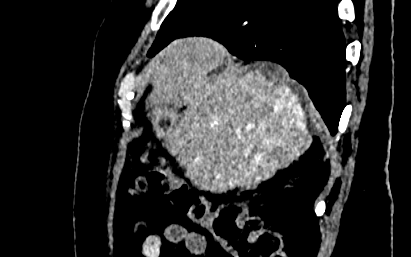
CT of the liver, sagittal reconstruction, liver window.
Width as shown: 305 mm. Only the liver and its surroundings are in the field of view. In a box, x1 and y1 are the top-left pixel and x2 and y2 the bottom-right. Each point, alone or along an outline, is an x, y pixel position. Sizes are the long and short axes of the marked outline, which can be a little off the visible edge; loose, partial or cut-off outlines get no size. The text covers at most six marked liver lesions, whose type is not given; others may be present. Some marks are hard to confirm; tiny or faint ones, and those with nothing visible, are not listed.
{"findings": "There is a hypoattenuating lesion in the right lobe.", "appearance": "Its attenuation is about 35 HU; the adjacent liver is about 80 HU. Its attenuation is heterogeneous, from about 10 to 80 HU.", "position": "It lies at (271, 75).", "impression": "Hypoattenuating lesion in the right lobe on this plane."}